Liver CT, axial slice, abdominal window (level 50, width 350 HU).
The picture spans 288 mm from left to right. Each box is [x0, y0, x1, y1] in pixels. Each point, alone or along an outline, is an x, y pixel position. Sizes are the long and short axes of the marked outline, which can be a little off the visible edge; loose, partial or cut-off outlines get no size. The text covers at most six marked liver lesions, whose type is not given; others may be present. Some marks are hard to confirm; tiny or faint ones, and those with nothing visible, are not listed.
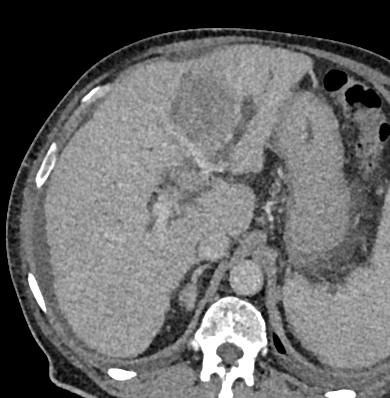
Findings: This slice shows a large hypoattenuating lesion in the left lobe. Its attenuation is about 60 HU; the adjacent liver is about 85 HU. It lies at (205, 110).
Conclusion: Large hypoattenuating lesion in the left lobe on this slice.